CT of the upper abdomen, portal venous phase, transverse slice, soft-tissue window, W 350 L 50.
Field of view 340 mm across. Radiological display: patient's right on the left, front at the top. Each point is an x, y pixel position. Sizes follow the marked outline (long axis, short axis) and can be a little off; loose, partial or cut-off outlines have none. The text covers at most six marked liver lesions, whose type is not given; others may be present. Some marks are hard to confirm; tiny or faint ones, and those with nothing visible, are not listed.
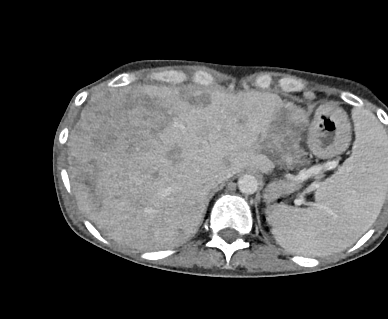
{"findings": "This slice shows nine marked areas, which belong to seven liver lesions. (1a) Large hypoattenuating part, mainly in the right lobe, at (136, 117). (1b) Hypoattenuating part, in the right liver lobe, at (86, 175). (2) Hypoattenuating lesion, in the left lobe, at (276, 134). (1c) 26 by 11 mm hypoattenuating, poorly enhancing part mostly in the left hepatic lobe, at (200, 99). (3) 18 by 14 mm hypoattenuating lesion in the right lobe, at (174, 154). (4) Hypoattenuating focal lesion, 9 by 7 mm, in the liver, at (226, 160).", "appearance": "Part 1a measures about 70 HU against about 90 HU in the liver around it.", "impression": "Multiple liver lesions in both lobes. All are hypoattenuating to the liver."}